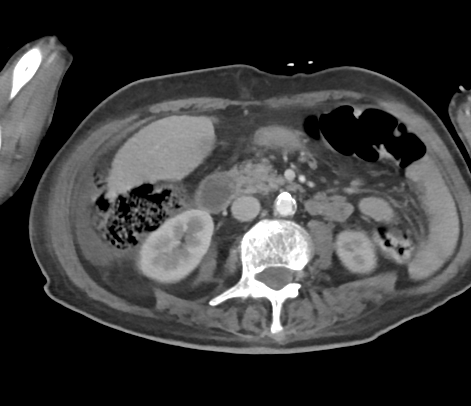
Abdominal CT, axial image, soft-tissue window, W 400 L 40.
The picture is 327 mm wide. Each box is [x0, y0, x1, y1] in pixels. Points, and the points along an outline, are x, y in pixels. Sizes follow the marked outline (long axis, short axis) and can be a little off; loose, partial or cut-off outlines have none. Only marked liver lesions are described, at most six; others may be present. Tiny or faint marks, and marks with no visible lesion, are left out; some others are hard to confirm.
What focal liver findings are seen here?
This slice shows a hypoattenuating lesion in the liver, subcapsular.
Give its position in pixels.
Location on the image: (205, 145).